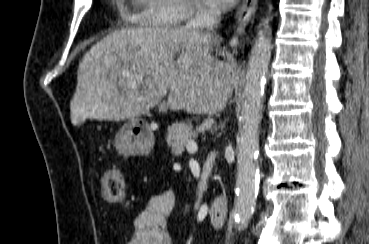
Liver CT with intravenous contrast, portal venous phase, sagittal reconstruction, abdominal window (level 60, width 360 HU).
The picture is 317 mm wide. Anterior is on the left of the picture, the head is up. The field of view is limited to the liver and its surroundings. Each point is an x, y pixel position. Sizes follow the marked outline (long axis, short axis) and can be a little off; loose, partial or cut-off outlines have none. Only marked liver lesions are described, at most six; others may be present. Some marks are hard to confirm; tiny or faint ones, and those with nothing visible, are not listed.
Description: This plane shows a rounded lesion with heterogeneous contrast enhancement in the left liver lobe, about 57 by 48 mm. It ranges from about 40 to 110 HU.
Summary: Rounded lesion with heterogeneous contrast enhancement in the left liver lobe, up to 5.7 cm here.